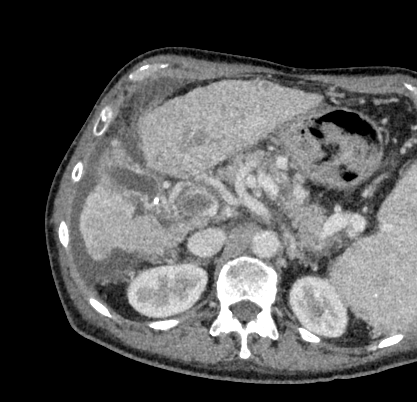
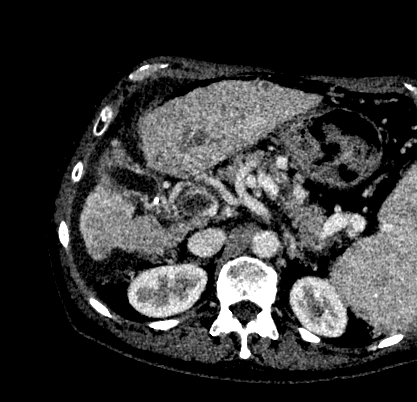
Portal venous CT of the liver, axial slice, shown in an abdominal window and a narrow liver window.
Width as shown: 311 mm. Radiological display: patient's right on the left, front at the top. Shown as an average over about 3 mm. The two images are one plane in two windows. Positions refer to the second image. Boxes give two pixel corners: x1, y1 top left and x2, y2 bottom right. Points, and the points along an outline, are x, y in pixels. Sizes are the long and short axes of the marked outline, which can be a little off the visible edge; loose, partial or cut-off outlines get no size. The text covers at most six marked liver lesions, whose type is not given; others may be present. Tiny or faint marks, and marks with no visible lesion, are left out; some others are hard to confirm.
A hypoattenuating lesion is seen in the liver. It measures about 80 HU against about 110 HU in the liver around it. Location on the image: (189, 139).